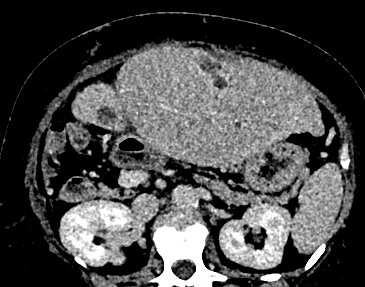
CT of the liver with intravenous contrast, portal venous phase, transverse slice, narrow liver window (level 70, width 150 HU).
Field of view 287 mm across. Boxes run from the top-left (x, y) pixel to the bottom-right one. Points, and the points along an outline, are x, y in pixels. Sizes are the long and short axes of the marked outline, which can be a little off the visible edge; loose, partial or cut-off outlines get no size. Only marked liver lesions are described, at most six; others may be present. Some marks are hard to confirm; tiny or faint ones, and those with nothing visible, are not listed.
- Findings: There are three marked areas on this slice; they are parts of two liver lesions. (1) 16 by 14 mm poorly enhancing, hypoattenuating focal lesion in the liver, within (97, 107) to (116, 124). (2a) 18 by 12 mm hypoattenuating, poorly enhancing part in the liver, within (199, 55) to (220, 73). (2b) Hypoattenuating part, 10 by 9 mm, in the liver, within (214, 77) to (226, 88).
- Appearance: Lesion 1's attenuation is about 40 HU; the adjacent liver is about 80 HU.
- Impression: Multiple liver lesions, up to 1.8 cm here. All are hypoattenuating to the liver.